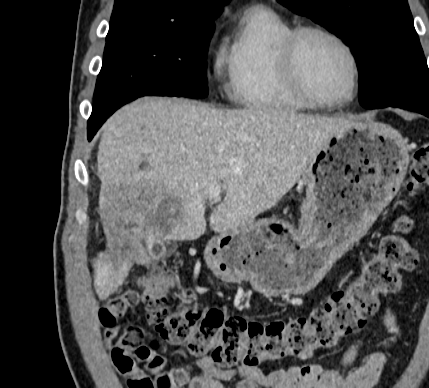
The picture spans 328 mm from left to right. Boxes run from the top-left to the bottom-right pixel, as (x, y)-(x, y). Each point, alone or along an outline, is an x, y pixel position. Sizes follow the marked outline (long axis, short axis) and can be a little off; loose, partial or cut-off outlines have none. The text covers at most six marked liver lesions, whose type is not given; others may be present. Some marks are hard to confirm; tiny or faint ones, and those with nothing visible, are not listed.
CT of the liver, portal venous phase, coronal reformat, abdominal window (level 50, width 350 HU).
Two focal liver lesions are marked on this plane. (1) Large lobulated hypoattenuating mass, mainly in the right lobe, at (135, 214). (2) Hypoattenuating focal lesion, 0.9 x 0.7 cm, in the liver, within (139, 161)-(148, 170). Lesion 2 is too small to characterize. Lesion 1 measures about 55 HU against about 90 HU in the liver around it. It is partially enhancing, ranging from about 25 to 85 HU. Its outline is notched, as when neighboring lesions touch.